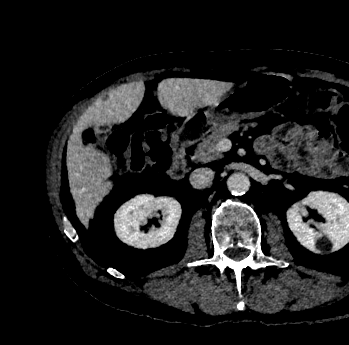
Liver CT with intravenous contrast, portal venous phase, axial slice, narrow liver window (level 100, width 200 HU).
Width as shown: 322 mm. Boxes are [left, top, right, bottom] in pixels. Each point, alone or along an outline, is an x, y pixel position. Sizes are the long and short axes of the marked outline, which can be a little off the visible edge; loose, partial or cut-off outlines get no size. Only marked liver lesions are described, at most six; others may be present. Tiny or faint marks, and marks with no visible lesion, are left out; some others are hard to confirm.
This slice shows a hypoattenuating lesion in the right lobe, anteriorly, about 7 by 5 mm. It is too small to characterize. Its edge follows 103,95 107,95 107,97 104,100 102,100.